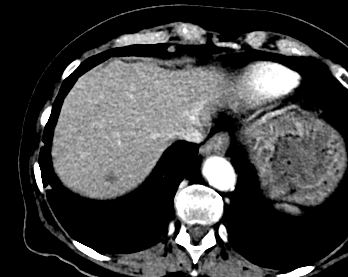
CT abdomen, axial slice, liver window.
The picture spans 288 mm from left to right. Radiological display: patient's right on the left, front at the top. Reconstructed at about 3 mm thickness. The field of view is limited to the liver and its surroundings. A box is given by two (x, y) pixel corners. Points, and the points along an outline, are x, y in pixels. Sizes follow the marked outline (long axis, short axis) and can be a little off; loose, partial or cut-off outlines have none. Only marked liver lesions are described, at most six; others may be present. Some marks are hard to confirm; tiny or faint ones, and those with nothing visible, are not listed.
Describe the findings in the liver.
Round hypoattenuating lesion in the right lobe, about 11 by 10 mm.
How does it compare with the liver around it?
Its attenuation is about 55 HU; the adjacent liver is about 85 HU.
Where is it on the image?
It lies within (104, 171)-(117, 182).